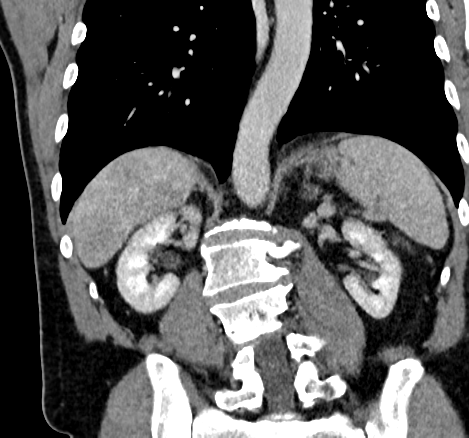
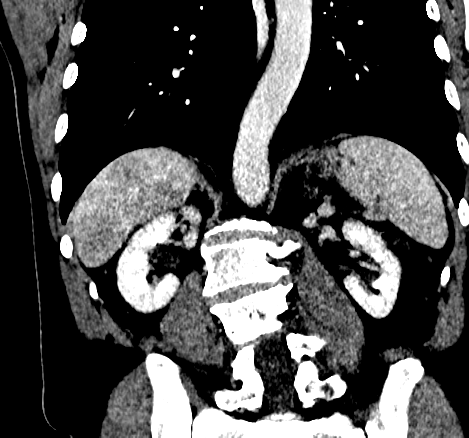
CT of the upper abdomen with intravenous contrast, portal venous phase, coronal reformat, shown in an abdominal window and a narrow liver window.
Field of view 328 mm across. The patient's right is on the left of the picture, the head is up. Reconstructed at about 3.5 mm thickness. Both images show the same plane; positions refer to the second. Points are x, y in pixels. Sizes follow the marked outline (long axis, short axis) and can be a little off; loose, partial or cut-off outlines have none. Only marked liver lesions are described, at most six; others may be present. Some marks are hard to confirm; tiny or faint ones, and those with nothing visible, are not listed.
There is a round hypoattenuating lesion in the right liver lobe, measuring about 3.4 x 3.2 cm. Its attenuation is about 85 HU; the adjacent liver is about 105 HU. Location on the image: (97, 236).